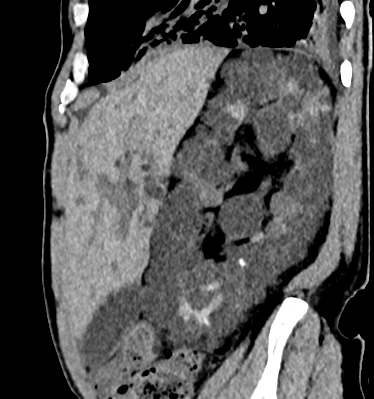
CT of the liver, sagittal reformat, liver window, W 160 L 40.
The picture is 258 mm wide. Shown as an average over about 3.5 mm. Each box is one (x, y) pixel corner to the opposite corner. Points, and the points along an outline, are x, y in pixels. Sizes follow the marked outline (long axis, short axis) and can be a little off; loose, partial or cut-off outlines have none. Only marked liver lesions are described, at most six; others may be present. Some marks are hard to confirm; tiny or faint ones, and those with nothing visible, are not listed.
On this image: This plane shows at least two marked areas that join into one lesion outside it. (1a) Part, in the liver, at (126, 195). (1b) Hypoattenuating part, 5 by 3 mm, in the right liver lobe, within (143, 165) to (147, 170).